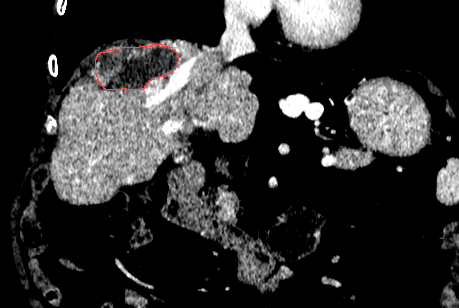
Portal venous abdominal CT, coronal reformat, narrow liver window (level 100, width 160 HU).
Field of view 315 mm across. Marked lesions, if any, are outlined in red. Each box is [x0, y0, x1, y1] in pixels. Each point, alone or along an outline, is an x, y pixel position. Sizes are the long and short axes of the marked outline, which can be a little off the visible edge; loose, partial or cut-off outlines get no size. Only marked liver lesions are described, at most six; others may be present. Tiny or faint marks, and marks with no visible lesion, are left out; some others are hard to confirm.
On this image: There is a hypoattenuating lesion in the right hepatic lobe, measuring about 57 x 28 mm. It is hypoattenuating to the liver parenchyma by about 65 HU (55 versus 120 HU). It enhances only in part, measuring from about 25 to 100 HU.
Impression: Hypoattenuating lesion, 5.7 cm, in the right hepatic lobe.